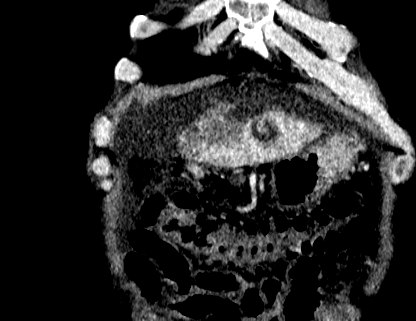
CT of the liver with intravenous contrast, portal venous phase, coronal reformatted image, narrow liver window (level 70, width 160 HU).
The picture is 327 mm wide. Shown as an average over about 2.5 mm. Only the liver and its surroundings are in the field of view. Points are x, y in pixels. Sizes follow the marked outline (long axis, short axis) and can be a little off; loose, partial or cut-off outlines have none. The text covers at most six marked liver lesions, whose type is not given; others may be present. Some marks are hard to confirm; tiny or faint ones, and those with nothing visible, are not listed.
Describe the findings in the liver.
A hypoattenuating lesion is seen in the left hepatic lobe; it measures about 2.2 x 1.8 cm on this plane.
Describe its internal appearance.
It is hypoattenuating to the liver parenchyma by about 65 HU (35 versus 100 HU). It is well circumscribed.